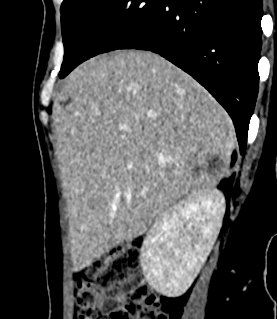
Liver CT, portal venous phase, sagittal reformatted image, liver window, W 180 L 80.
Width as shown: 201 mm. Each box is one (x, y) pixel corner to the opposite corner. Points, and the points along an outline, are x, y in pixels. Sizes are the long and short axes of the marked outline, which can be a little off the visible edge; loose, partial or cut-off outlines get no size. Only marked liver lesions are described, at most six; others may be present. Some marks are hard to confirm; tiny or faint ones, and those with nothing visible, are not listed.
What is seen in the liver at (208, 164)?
Hypoattenuating focal lesion in the right liver lobe, posteriorly. Its attenuation is about 75 HU; the adjacent liver is about 100 HU. It shows heterogeneous contrast enhancement, from about 45 to 105 HU.
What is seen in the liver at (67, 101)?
Hypoattenuating lesion in the liver, about 11 x 6 mm.